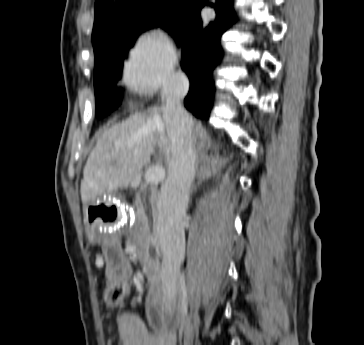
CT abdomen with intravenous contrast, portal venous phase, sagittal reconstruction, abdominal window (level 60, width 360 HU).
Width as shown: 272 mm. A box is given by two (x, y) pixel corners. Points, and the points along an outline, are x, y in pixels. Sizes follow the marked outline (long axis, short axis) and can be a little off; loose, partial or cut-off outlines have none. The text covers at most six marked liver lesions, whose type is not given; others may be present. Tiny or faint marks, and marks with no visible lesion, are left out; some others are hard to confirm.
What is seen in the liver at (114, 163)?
Hypoattenuating lesion in the liver, about 0.8 cm. It is too small to characterize.
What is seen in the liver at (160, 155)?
Poorly enhancing, hypoattenuating lesion in the liver. Its attenuation is about 55 HU; the adjacent liver is about 110 HU.